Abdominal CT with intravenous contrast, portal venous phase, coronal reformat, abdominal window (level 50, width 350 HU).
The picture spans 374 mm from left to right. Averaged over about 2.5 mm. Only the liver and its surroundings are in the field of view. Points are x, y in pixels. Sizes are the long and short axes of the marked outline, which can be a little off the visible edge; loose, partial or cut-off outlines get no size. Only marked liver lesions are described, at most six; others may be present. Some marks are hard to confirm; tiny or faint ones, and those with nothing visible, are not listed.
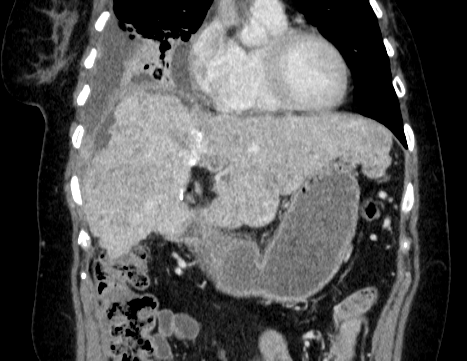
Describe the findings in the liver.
At least two marked liver lesions are seen on this plane. (1) Hypoattenuating lesion, in the liver, at (182, 139). (2) Hypoattenuating focal lesion, in the left liver lobe, at (271, 182).
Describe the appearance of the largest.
Lesion 1's attenuation is about 85 HU; the adjacent liver is about 125 HU.